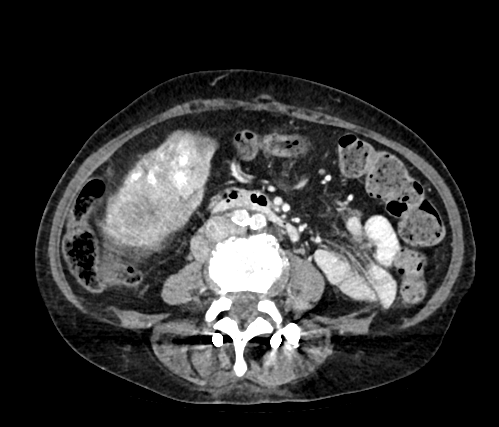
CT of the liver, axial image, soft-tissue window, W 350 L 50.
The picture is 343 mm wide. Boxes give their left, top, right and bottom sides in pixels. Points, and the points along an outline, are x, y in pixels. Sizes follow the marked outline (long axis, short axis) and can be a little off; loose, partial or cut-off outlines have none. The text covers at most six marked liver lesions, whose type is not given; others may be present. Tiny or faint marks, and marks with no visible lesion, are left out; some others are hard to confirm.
There is a large oval lesion mainly in the right lobe. It is larger on the slices above. Its attenuation is heterogeneous, from about 80 to 195 HU. It lies at (158, 197).